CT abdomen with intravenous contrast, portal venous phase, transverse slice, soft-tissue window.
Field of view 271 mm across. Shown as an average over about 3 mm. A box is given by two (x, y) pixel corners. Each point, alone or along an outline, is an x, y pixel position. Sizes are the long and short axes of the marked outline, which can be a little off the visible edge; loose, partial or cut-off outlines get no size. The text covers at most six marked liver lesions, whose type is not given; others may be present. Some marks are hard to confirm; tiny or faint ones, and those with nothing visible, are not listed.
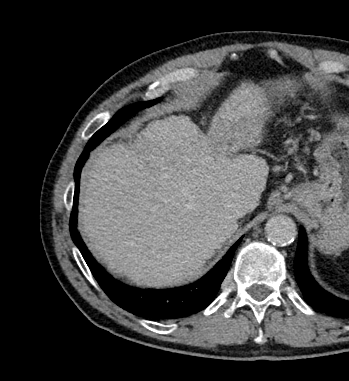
No focal liver lesion is marked on this slice.